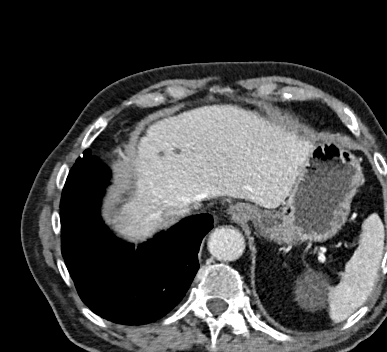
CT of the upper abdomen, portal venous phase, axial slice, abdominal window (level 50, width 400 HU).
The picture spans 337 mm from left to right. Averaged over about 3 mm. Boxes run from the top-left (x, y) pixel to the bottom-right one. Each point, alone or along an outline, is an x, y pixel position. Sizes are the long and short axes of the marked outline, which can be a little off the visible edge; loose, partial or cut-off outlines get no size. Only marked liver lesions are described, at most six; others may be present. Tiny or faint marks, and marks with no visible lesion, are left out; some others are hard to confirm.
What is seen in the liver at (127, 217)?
Hypoattenuating focal lesion in the liver. This slice passes near its upper end. Its attenuation is about 100 HU; the adjacent liver is about 125 HU.
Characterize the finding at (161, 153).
Hypoattenuating lesion in the liver. This slice passes near its upper end.
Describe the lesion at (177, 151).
Hypoattenuating lesion in the liver, about 6 mm. It is too small to characterize.